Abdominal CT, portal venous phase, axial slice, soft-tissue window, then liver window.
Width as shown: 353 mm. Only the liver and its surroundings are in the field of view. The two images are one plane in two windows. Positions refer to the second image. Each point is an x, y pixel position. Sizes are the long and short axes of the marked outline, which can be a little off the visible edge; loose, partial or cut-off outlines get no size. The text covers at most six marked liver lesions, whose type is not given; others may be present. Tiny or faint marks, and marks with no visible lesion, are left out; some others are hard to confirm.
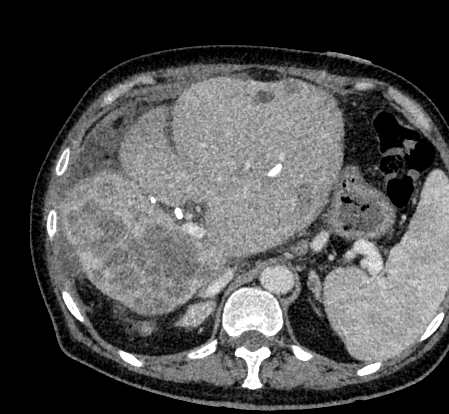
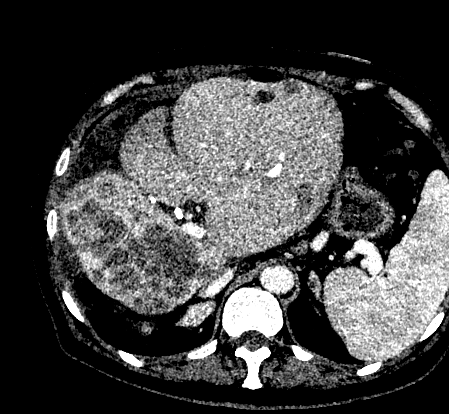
Four marked liver lesions are seen on this slice. (1) 124 x 75 mm hypoattenuating mass lesion mostly in the right hepatic lobe, at (127, 251). (2) 22 x 14 mm hypoattenuating lesion in the left liver lobe, at (304, 196). (3) 15 x 13 mm hypoattenuating, poorly enhancing lesion in the left liver lobe, abutting the liver capsule, at (291, 86). (4) Hypoattenuating lesion, 16 x 11 mm, in the left hepatic lobe, at (263, 96). Lesion 1 measures about 70 HU against about 90 HU in the liver around it. It is partially enhancing, ranging from about 35 to 115 HU.